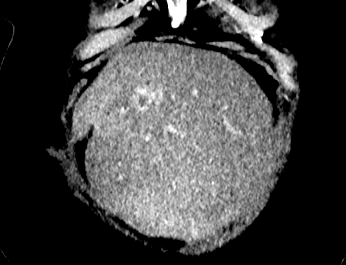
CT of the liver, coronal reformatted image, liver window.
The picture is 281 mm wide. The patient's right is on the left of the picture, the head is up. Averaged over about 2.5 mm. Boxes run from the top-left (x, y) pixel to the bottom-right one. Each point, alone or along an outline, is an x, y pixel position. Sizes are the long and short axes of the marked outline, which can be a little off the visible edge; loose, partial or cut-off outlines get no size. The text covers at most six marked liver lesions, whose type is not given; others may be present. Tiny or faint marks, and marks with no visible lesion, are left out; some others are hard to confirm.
{"findings": "Faintly hypoattenuating focal lesion in the liver.", "appearance": "It measures about 70 HU against about 80 HU in the liver around it.", "position": "It lies at (141, 100).", "impression": "Faintly hypoattenuating focal lesion in the liver."}